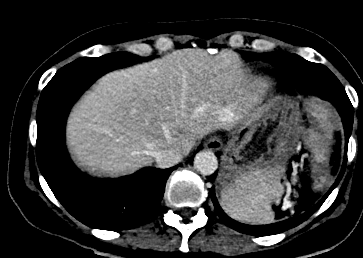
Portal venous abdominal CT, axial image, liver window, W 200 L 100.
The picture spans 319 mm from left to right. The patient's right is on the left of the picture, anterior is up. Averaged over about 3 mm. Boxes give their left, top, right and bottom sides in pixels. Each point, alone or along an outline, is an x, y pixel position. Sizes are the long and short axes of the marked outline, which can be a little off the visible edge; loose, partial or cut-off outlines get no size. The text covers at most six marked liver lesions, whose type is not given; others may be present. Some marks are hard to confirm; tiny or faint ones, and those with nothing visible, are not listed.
{"findings": "There is a rounded hyperattenuating lesion in the left lobe, measuring about 1.4 x 1.2 cm.", "appearance": "It measures about 150 HU against about 110 HU in the liver around it.", "position": "(221, 109) (230, 109) (231, 111) (230, 120) (224, 122) (220, 121) (220, 110).", "impression": "Rounded hyperattenuating lesion in the left lobe, up to 1.4 cm here."}